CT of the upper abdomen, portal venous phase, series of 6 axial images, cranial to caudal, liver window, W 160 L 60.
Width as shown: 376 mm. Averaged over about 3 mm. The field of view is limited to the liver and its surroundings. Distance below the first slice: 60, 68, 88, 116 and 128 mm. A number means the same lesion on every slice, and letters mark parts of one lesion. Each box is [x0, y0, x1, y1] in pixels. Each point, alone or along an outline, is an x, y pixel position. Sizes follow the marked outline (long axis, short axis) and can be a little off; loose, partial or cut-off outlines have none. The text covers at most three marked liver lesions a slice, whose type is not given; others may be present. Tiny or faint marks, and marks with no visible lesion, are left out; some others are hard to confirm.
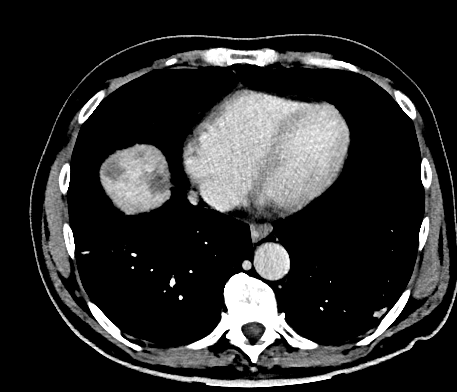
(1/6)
One marked liver lesion appears as at least two separate parts on this slice. (1a) Hypoattenuating part in the right hepatic lobe, at (120, 170). This slice passes near its upper end. (1b) Poorly enhancing, hypoattenuating part mainly in the right lobe, at (156, 181). This slice passes near its upper end. Part 1a is hypoattenuating to the liver parenchyma by about 25 HU (70 versus 95 HU).
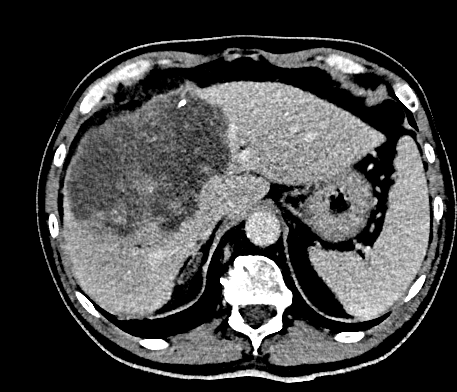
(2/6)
(1) There is a hypoattenuating lesion mainly in the right lobe, measuring about 151 by 104 mm. Its attenuation is about 35 HU; the adjacent liver is about 80 HU. A markedly hyperattenuating focus of over 1000 HU lies within it at (182, 102). Position: [66, 92, 229, 236].
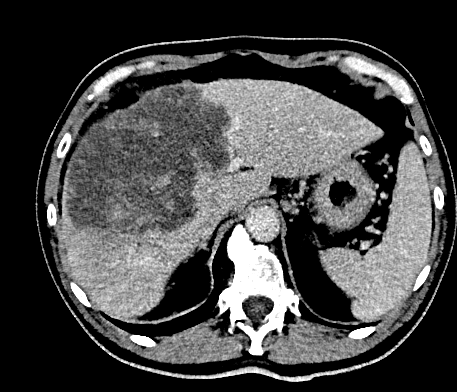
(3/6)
(1) There is a poorly enhancing, hypoattenuating mass lesion mainly in the right lobe, measuring about 156 by 108 mm. It measures about 35 HU against about 80 HU in the liver around it. Position: [66, 85, 229, 235].
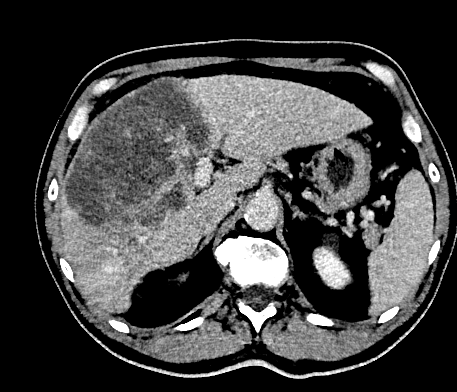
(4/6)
(1) Poorly enhancing, hypoattenuating lesion mostly in the right hepatic lobe, about 140 by 100 mm. Its attenuation is about 35 HU; the adjacent liver is about 75 HU. Location on the image: [65, 78, 210, 231].
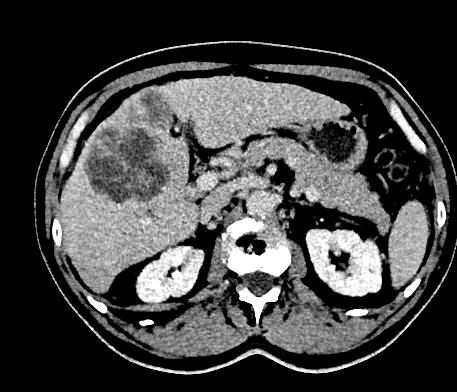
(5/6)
This slice shows two marked areas that join into one lesion outside it. (1a) Large hypoattenuating, poorly enhancing part, in the right lobe, at (121, 165). It is larger on the slices above. (1b) Oval poorly enhancing, hypoattenuating part in the liver, at (158, 114). It is larger on the slices above. Part 1a is hypoattenuating to the liver parenchyma by about 45 HU (40 versus 85 HU).
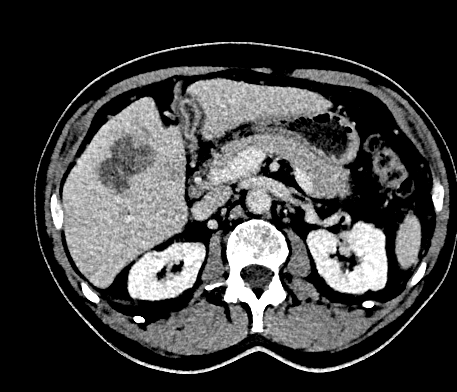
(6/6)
(1) There is a poorly enhancing, hypoattenuating mass lesion in the right liver lobe. It is larger on the slices above. It is hypoattenuating to the liver parenchyma by about 50 HU (40 versus 90 HU). Position: (128, 157).
Conclusion: Marked liver lesions in the right lobe; areas that are separate on one slice join above or below it.